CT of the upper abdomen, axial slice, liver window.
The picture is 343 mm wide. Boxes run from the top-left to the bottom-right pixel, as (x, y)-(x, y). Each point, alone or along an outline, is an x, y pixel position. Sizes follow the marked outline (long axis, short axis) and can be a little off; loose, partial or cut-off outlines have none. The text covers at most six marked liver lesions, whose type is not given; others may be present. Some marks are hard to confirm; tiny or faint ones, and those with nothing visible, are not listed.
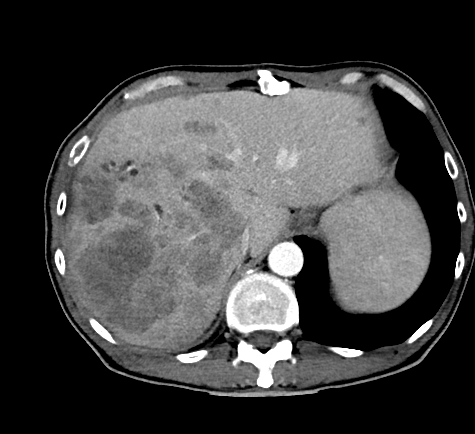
This slice shows at least three marked areas, which belong to at least two liver lesions. (1a) Hypoattenuating part, 130 x 121 mm overall, mainly in the right lobe, within (75, 154)-(243, 330). (1b) 19 x 13 mm hypoattenuating part in the left liver lobe, within (207, 154)-(231, 171). (2) 23 x 10 mm hypoattenuating focal lesion mainly in the left lobe, within (185, 121)-(215, 135). Part 1a's attenuation is about 60 HU; the adjacent liver is about 80 HU. Its outline is notched, as when neighboring lesions touch.